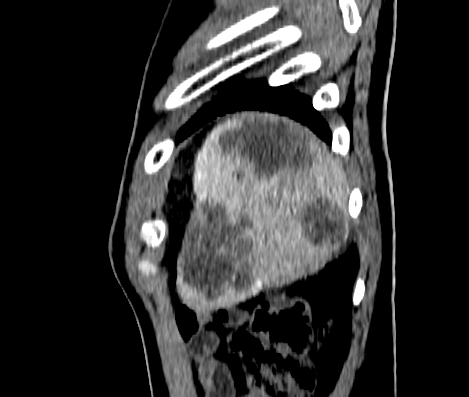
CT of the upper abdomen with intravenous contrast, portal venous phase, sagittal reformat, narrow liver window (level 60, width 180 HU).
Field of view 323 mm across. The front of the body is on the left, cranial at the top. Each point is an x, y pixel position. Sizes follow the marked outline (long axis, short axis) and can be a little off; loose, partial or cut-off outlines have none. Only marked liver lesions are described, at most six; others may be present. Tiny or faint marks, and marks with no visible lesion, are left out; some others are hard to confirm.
This plane shows three marked areas, which belong to two liver lesions. (1a) Poorly enhancing, hypoattenuating part, 69 x 50 mm, in the right liver lobe, abutting the liver capsule, at (215, 256). (1b) Lobulated hypoattenuating part in the right lobe, 67 x 44 mm overall, at (269, 146). (2) Hypoattenuating, poorly enhancing lesion, 36 x 30 mm, in the right lobe, at (322, 221). Part 1a is hypoattenuating to the liver parenchyma by about 45 HU (35 versus 80 HU).